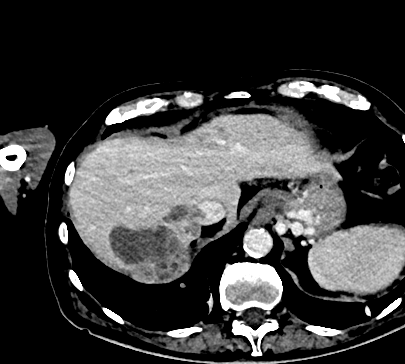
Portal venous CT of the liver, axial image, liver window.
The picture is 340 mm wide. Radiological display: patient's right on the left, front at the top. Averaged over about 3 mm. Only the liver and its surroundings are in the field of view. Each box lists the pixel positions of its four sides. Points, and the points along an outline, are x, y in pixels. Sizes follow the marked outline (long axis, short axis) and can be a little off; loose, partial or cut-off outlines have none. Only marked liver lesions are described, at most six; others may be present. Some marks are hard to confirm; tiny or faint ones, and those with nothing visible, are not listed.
Description: One marked liver lesion appears as two separate parts on this slice. (1a) Poorly enhancing, hypoattenuating part, 6.9 x 4.6 cm, in the right liver lobe, within left=110, top=226, right=187, bottom=280. (1b) Lobulated hypoattenuating part in the liver, at (179, 213). Part 1a's attenuation is about 45 HU; the adjacent liver is about 95 HU.